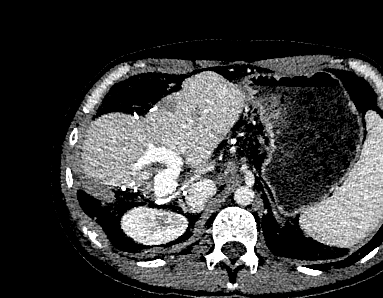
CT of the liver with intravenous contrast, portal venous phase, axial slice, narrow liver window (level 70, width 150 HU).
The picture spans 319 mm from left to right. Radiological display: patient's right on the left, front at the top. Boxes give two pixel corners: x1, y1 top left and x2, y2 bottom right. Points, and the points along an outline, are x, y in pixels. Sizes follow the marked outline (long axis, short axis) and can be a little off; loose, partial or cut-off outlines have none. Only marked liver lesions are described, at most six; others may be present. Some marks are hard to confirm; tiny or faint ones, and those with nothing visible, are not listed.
FINDINGS: There is a round hypoattenuating lesion in the liver, measuring about 1.2 x 1.2 cm. It measures about 70 HU against about 95 HU in the liver around it. Its outline runs through 168,98 171,98 175,101 175,106 173,111 169,111 162,106 164,100.
Conclusion: Round hypoattenuating lesion in the liver, 1.2 cm on this slice.